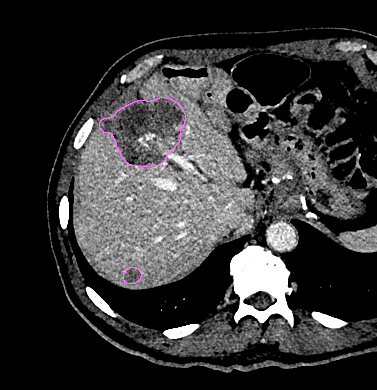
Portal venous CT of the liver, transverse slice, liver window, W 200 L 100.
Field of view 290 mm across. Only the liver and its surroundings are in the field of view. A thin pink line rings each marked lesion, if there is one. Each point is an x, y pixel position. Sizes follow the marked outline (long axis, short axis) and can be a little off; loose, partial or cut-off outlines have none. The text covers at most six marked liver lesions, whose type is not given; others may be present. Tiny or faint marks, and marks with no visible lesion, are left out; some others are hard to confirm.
Findings: This slice shows two marked liver lesions. (1) Hypoattenuating lesion, 6.6 x 5.0 cm, mostly in the right hepatic lobe, at (144, 131). (2) 1.3 x 1.1 cm round hypoattenuating lesion in the right liver lobe, posteriorly, at (132, 275). Lesion 1 measures about 65 HU against about 110 HU in the liver around it. It enhances only in part, measuring from about 35 to 120 HU.
IMPRESSION: Multiple liver lesions in the right lobe, up to 6.6 cm here.